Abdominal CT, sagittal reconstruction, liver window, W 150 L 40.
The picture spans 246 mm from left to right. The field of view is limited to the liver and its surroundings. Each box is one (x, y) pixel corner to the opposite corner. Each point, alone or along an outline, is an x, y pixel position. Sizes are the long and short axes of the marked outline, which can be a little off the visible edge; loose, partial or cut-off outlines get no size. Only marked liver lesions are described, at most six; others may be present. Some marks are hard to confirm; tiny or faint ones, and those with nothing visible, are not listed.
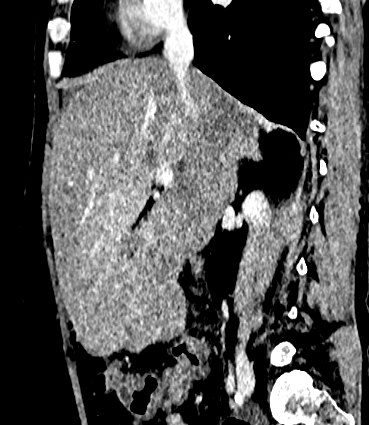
On this image: At least four marked liver lesions are seen on this plane. (1) Heterogeneous lesion in the liver, at (186, 193). Only its margin lies in this plane. (2) Mildly hypoattenuating lesion in the liver, at (162, 263). (3) Hypoattenuating lesion, in the liver, at (153, 151). This plane passes near its edge. (4) Hypoattenuating focal lesion in the liver, at (129, 331). This plane passes near its edge. Lesion 1 could be a cluster of lesions or two adjacent lesions that have merged.
IMPRESSION: Multiple liver lesions.